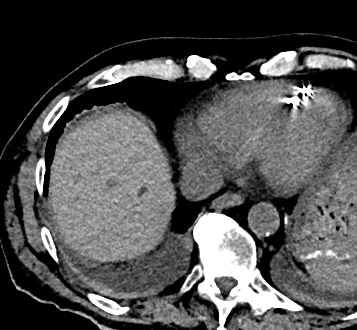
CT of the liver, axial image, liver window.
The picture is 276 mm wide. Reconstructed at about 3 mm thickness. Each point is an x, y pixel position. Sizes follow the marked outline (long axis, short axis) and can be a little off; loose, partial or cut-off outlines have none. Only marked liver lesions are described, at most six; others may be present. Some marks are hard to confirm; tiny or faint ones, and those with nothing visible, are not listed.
FINDINGS: This slice shows a hypoattenuating lesion in the right hepatic lobe, about 8 x 5 mm. It is too small to characterize. Position: (142, 190).
IMPRESSION: Hypoattenuating lesion in the right hepatic lobe, up to 8 mm here.